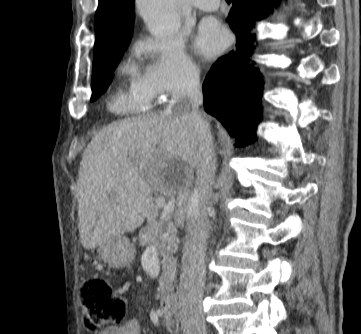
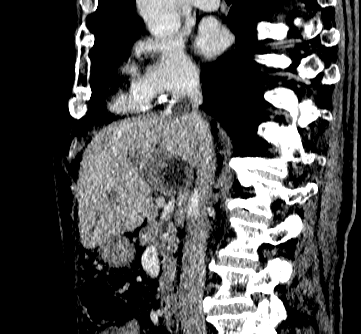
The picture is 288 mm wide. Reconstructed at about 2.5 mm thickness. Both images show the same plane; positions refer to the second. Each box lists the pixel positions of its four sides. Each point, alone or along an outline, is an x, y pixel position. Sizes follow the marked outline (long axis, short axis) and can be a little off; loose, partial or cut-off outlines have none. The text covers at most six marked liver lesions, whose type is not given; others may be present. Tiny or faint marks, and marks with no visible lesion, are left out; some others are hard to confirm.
Portal venous liver CT, sagittal reconstruction, shown in an abdominal window and a narrow liver window.
{"findings": "Two focal liver lesions are marked on this plane. (1) Hypoattenuating lesion, 33 by 27 mm, in the liver, outline (157, 154) (162, 154) (163, 156) (172, 159) (173, 161) (178, 161) (183, 164) (188, 173) (187, 180) (183, 186) (176, 188) (175, 190) (164, 190) (163, 188) (159, 188) (153, 185) (149, 178) (148, 168). (2) Hypoattenuating lesion in the liver, at (177, 110). Only its margin lies in this plane.", "appearance": "Lesion 1 measures about 30 HU against about 70 HU in the liver around it. It enhances only in part, measuring from about 0 to 65 HU.", "impression": "Multiple liver lesions, up to 3.3 cm here."}